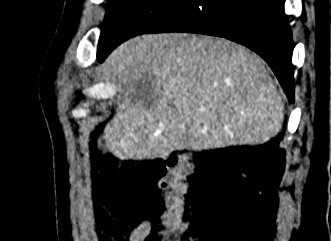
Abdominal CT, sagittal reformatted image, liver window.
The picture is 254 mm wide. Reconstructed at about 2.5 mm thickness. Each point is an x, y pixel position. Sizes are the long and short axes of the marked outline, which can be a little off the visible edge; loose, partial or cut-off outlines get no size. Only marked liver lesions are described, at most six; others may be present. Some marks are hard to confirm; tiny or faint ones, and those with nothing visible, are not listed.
Findings: Hypoattenuating lesion in the right liver lobe, about 28 by 23 mm. It is hypoattenuating to the liver parenchyma by about 25 HU (35 versus 60 HU).
Summary: Hypoattenuating lesion in the right liver lobe, 2.8 cm on this plane.